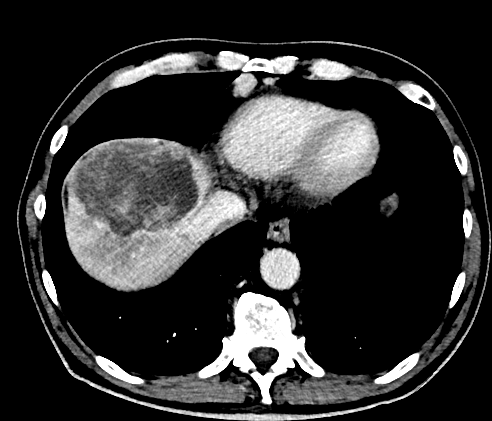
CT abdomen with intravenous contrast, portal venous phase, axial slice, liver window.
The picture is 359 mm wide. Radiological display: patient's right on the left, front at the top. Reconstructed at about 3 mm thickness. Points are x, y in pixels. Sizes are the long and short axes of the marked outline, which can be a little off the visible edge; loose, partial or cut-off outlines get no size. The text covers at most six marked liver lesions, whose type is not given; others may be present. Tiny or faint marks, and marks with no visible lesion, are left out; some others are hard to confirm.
This slice shows a hypoattenuating, poorly enhancing lesion mostly in the right hepatic lobe, about 90 by 68 mm. Its attenuation is about 50 HU; the adjacent liver is about 95 HU.